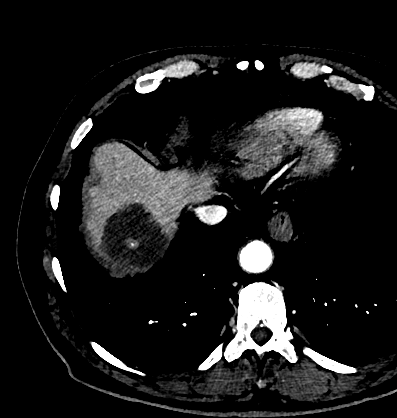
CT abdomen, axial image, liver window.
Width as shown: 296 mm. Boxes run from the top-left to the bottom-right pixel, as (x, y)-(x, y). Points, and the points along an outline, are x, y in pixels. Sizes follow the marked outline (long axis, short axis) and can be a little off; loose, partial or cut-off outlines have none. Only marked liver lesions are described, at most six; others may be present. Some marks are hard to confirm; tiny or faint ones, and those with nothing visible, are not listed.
On this image: Round hypoattenuating lesion in the right liver lobe, subcapsular, about 5.2 x 5.0 cm. It is hypoattenuating to the liver parenchyma by about 65 HU (30 versus 95 HU). Outline: (128, 204) (142, 205) (151, 213) (160, 225) (167, 239) (167, 245) (159, 259) (153, 264) (144, 268) (119, 270) (110, 266) (106, 262) (99, 247) (103, 227) (106, 220) (123, 206).
IMPRESSION: Round hypoattenuating lesion in the right liver lobe, 5.2 cm on this slice.